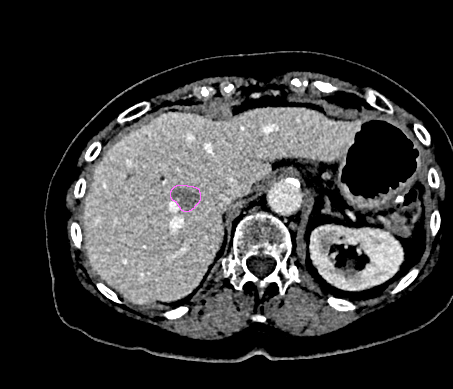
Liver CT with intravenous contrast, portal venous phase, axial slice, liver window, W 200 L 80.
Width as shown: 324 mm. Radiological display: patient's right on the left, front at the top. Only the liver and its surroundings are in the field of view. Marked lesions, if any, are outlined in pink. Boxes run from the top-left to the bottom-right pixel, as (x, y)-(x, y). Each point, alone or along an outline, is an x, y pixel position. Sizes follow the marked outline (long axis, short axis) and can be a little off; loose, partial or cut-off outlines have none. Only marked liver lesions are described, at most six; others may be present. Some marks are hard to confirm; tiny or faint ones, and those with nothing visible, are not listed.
FINDINGS: A hypoattenuating lesion is seen in the right hepatic lobe; it measures about 21 by 17 mm on this slice. It measures about 70 HU against about 105 HU in the liver around it.
Conclusion: Hypoattenuating lesion, 2.1 cm, in the right hepatic lobe.